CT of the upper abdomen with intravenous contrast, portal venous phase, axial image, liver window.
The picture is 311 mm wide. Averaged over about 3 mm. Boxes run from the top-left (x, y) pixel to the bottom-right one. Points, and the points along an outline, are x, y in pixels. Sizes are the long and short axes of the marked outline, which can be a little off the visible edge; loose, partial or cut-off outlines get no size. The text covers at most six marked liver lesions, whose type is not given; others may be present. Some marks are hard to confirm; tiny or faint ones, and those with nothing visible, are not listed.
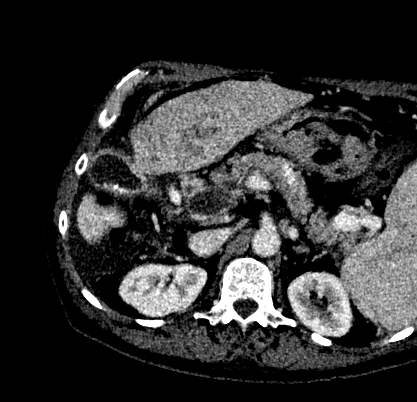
A hypoattenuating lesion is seen in the liver. It measures about 90 HU against about 110 HU in the liver around it. It could be a cluster of lesions or two adjacent lesions that have merged. It lies at (188, 139).